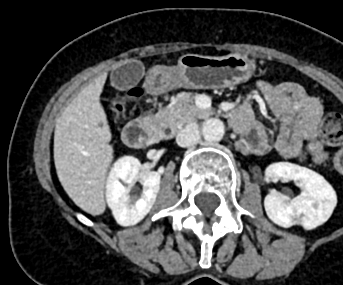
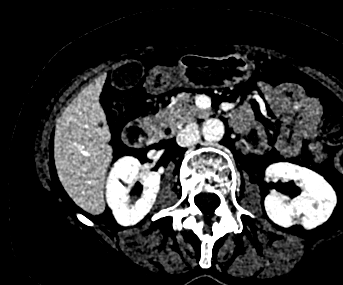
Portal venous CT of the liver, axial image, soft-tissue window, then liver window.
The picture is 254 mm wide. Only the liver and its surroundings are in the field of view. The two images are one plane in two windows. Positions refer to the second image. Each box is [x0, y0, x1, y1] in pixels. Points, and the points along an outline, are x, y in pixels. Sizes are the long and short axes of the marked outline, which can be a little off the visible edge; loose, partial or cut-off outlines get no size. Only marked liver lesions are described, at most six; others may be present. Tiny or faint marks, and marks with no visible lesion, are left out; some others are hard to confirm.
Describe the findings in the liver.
This slice shows a hypoattenuating focal lesion in the right lobe, about 5 mm. It is too small to characterize.
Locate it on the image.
Its bounding box is [98, 122, 103, 127].